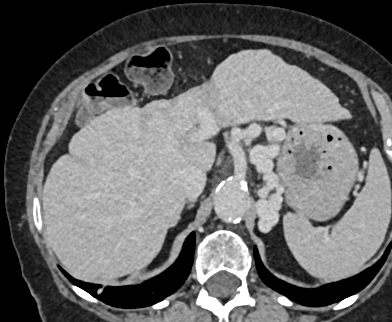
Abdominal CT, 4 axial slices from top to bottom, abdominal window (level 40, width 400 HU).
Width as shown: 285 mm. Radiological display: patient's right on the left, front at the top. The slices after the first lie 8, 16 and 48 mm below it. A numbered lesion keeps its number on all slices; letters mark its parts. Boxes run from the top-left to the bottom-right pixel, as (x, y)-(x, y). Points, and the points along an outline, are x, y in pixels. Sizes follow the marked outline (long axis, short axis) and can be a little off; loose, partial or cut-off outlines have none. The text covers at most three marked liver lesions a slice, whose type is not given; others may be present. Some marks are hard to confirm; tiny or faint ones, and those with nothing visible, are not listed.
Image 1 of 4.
(1) This slice shows an ovoid hypoattenuating lesion in the left lobe, about 1.8 x 1.3 cm. Its attenuation is about 95 HU; the adjacent liver is about 120 HU. Position: (199, 83)-(218, 106).
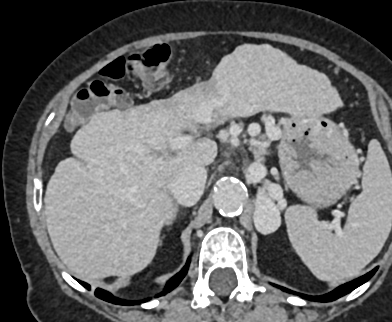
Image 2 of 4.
(1) There is a hypoattenuating focal lesion in the left lobe, subcapsular. It is hypoattenuating to the liver parenchyma by about 45 HU (80 versus 125 HU). Position: (208, 89).
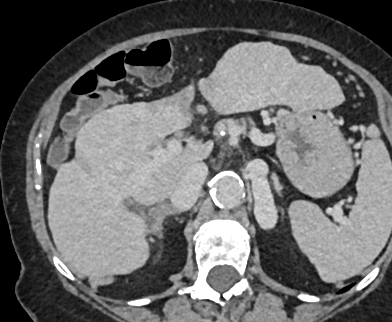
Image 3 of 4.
(1) Hypoattenuating lesion in the left hepatic lobe. This slice passes near its lower end. Position: (209, 85).
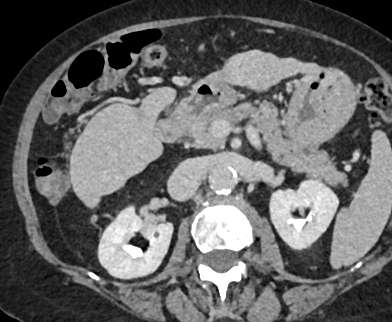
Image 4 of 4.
(2) This slice shows a hypoattenuating focal lesion in the liver. It lies at (140, 115).
Impression: The scan holds two marked liver lesions.